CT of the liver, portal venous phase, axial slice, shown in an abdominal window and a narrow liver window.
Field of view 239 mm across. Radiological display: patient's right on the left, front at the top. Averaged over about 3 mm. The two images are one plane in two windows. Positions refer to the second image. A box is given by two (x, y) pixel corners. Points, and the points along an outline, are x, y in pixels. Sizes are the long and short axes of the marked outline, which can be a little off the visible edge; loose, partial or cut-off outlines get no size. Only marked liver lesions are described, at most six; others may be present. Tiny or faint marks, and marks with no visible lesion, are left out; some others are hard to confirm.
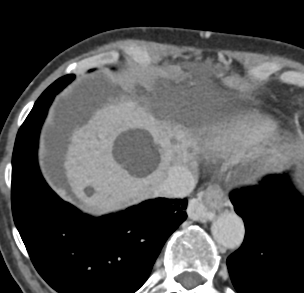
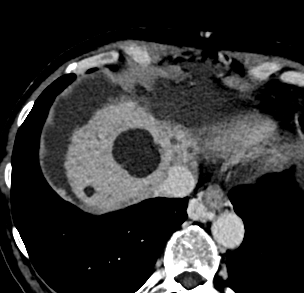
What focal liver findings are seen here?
This slice shows four marked areas, which belong to three liver lesions. (1) Rounded hypoattenuating lesion, 3.9 x 3.3 cm, in the liver, within (113, 129)-(159, 176). (2) 0.9 cm hypoattenuating lesion in the right liver lobe, within (84, 186)-(94, 196). (3a) Hypoattenuating part, in the left liver lobe, at (174, 141). This slice passes near its upper end. (3b) Hypoattenuating part, in the liver, at (190, 150). This slice passes near its upper end. At this size, lesion 2 is too small to characterize.
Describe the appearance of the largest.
Lesion 1's attenuation is about 10 HU; the adjacent liver is about 95 HU. It is well circumscribed.